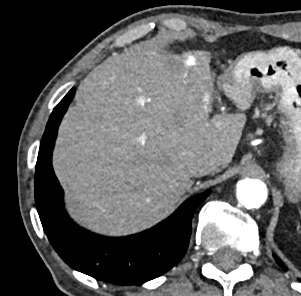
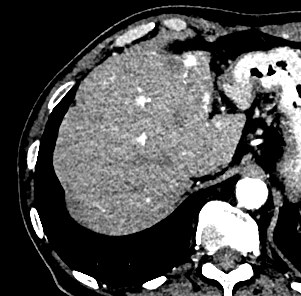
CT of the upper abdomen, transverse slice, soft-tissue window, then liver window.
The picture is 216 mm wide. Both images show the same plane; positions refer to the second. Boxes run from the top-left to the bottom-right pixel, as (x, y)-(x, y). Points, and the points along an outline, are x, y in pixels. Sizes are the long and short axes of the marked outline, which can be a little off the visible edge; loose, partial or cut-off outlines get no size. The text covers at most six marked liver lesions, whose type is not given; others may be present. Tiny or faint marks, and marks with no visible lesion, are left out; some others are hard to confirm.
Description: Markedly hyperattenuating focal lesion in the left hepatic lobe, about 0.8 cm. It is too small to characterize. Its edge follows (188, 56) (194, 57) (195, 60) (193, 64) (190, 65) (186, 63) (186, 58).
Summary: Markedly hyperattenuating focal lesion, 8 mm, in the left hepatic lobe.